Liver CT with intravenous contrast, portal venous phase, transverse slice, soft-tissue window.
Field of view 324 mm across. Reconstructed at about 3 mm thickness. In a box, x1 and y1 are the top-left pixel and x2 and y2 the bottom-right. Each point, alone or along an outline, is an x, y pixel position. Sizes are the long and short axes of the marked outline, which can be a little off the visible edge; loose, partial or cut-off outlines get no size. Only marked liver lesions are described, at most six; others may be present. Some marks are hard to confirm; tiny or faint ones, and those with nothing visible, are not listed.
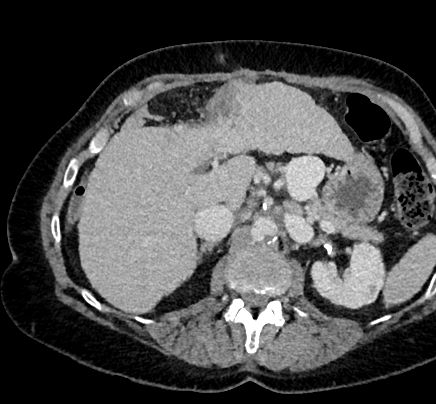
Findings: A hypoattenuating, poorly enhancing focal lesion is seen in the left lobe. It is hypoattenuating to the liver parenchyma by about 45 HU (60 versus 105 HU). Location on the image: (225, 105).
Impression: Hypoattenuating, poorly enhancing focal lesion in the left lobe on this slice.